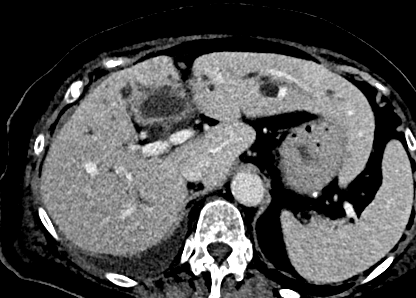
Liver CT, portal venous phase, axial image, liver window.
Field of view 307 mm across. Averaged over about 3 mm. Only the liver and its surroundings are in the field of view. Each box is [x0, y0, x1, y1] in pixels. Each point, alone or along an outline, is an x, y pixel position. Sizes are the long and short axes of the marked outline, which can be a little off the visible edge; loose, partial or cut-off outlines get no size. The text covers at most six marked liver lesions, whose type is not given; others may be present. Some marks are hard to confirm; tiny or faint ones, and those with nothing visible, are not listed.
Three focal liver lesions are marked on this slice. (1) Oval hypoattenuating mass lesion, in the liver, at (162, 102). It is larger on the slices above. (2) Round hypoattenuating focal lesion, 1.7 x 1.6 cm, in the left hepatic lobe, within [260, 77, 281, 97]. (3) Hypoattenuating lesion, 0.9 cm, in the liver, within [121, 86, 130, 97]. Lesion 1 is hypoattenuating to the liver parenchyma by about 45 HU (25 versus 70 HU).